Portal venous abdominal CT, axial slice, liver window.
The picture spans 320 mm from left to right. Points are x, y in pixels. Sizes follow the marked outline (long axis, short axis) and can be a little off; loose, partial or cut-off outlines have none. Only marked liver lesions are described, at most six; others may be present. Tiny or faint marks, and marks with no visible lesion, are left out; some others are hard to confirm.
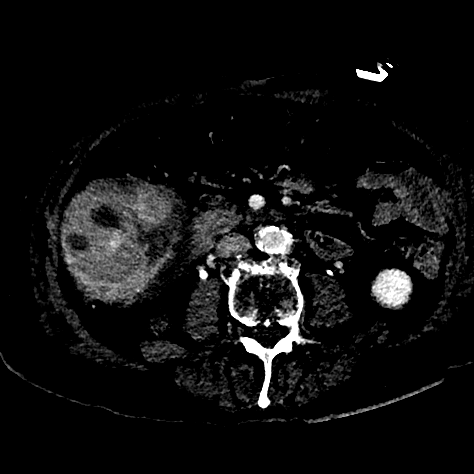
On this image: This slice shows a lesion in the right liver lobe, about 8.4 x 7.7 cm. It enhances unevenly, from about 40 to 115 HU.
Summary: Lesion in the right liver lobe, up to 8.4 cm here.